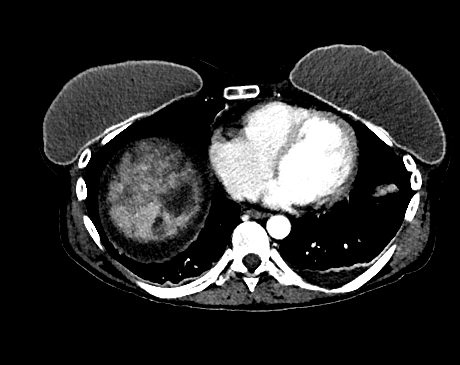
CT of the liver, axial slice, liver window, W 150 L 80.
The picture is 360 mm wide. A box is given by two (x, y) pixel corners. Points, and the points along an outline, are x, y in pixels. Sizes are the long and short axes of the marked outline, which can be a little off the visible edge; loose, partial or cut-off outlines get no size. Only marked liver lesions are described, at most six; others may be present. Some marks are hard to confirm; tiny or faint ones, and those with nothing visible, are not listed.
On this image: One marked liver lesion appears as at least two separate parts on this slice. (1a) Hypoattenuating part in the right hepatic lobe, at (178, 199). This slice passes near its upper end. (1b) Part, in the liver, abutting the liver capsule, at (173, 151). This slice passes near its upper end. Part 1a's attenuation is about 35 HU; the adjacent liver is about 85 HU. It is heterogeneous, ranging from about 15 to 75 HU. It may consist of adjoining lesions.